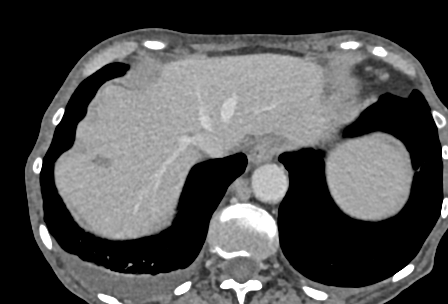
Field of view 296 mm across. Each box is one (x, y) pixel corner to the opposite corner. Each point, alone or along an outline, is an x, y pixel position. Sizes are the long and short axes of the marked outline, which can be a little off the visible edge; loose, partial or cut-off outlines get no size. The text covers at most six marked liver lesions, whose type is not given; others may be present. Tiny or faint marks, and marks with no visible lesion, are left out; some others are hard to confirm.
CT of the liver with intravenous contrast, portal venous phase, axial image, soft-tissue window.
An ovoid poorly enhancing, hypoattenuating focal lesion is seen in the right hepatic lobe; it measures about 13 by 8 mm on this slice. It measures about 50 HU against about 100 HU in the liver around it. Its edge follows 98,154 108,157 111,160 111,164 105,168 93,163 92,159.